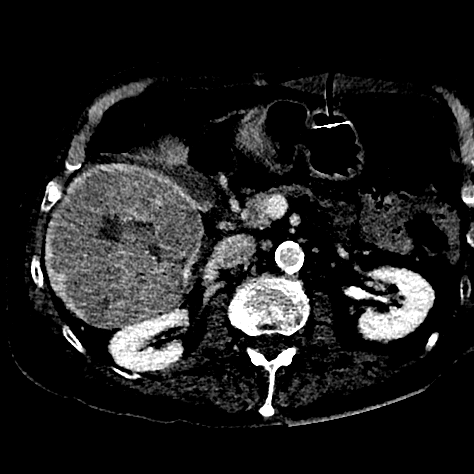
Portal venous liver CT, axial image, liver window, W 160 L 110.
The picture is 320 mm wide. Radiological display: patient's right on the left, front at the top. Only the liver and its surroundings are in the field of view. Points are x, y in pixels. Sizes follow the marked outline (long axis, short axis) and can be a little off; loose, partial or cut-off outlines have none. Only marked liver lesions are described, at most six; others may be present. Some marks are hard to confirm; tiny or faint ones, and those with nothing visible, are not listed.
Description: A round mass is seen mostly in the right hepatic lobe; it measures about 114 x 101 mm on this slice.
Conclusion: Round mass mostly in the right hepatic lobe, up to 11.4 cm here.